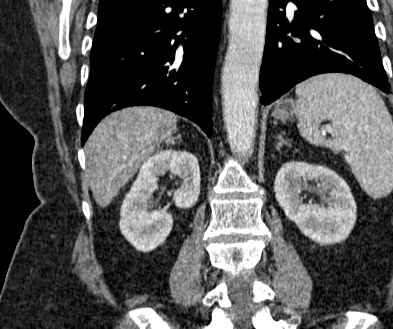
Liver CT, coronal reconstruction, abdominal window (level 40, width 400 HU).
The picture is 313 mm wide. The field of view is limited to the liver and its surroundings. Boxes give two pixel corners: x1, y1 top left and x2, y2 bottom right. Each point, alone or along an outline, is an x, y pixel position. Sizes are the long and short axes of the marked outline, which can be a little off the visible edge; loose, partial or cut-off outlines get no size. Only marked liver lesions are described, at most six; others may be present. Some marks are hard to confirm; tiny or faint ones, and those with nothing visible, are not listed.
Description: There is a hypoattenuating lesion in the right lobe. Its attenuation is about 50 HU; the adjacent liver is about 75 HU. Position: (161, 132).
Summary: Hypoattenuating lesion in the right lobe on this plane.